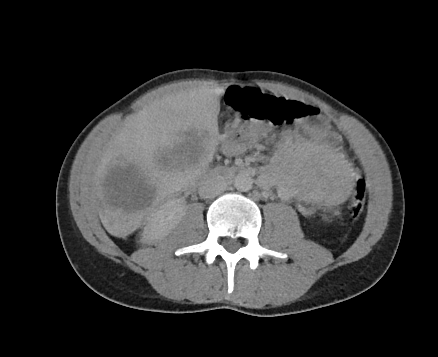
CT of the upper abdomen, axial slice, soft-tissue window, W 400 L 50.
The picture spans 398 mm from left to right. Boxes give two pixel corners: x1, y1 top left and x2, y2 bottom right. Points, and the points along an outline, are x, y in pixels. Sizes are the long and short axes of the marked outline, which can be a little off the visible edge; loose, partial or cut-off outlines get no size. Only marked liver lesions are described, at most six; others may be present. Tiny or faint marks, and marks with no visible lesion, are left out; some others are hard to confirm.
{"findings": "Two marked liver lesions are seen on this slice. (1) Hypoattenuating lesion, 55 x 48 mm, in the right liver lobe, within x1=100 y1=155 x2=156 y2=213. (2) Hypoattenuating mass, 57 x 35 mm, in the liver, within x1=154 y1=128 x2=210 y2=170.", "appearance": "Lesion 1's attenuation is about 25 HU; the adjacent liver is about 70 HU.", "impression": "Two liver lesions, the largest 5.7 cm on this slice."}